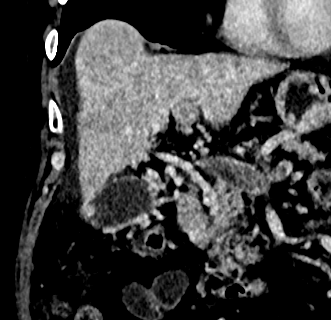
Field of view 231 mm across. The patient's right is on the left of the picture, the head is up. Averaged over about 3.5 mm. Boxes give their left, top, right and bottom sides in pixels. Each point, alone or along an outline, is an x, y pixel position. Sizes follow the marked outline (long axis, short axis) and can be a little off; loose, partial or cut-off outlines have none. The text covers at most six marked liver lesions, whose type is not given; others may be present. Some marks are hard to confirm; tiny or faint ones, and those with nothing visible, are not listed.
CT of the liver with intravenous contrast, portal venous phase, coronal reformat, liver window.
Description: A nearly isoattenuating lesion is seen in the right hepatic lobe, subcapsular. It lies at (108, 53).
Summary: Nearly isoattenuating lesion in the right hepatic lobe.